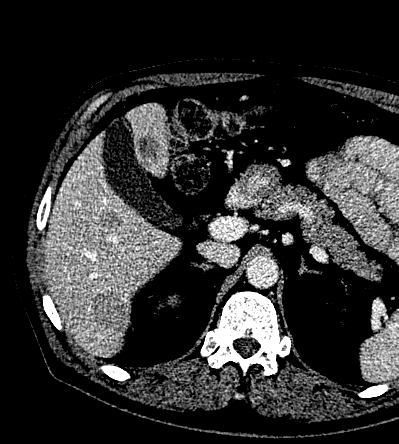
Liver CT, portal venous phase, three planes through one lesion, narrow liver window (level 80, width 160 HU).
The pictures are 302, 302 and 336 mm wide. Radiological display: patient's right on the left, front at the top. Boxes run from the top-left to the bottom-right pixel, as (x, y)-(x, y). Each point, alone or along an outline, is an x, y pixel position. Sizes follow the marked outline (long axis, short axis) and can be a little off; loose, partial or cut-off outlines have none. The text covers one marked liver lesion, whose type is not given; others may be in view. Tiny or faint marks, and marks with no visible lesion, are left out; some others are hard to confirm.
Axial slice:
Hypoattenuating lesion in the right hepatic lobe, about 31 by 25 mm. It is hypoattenuating to the liver parenchyma by about 20 HU (75 versus 95 HU). Its outline runs through (106, 292) (112, 292) (116, 294) (127, 308) (126, 321) (120, 328) (105, 327) (95, 319) (92, 309) (93, 300) (98, 294).
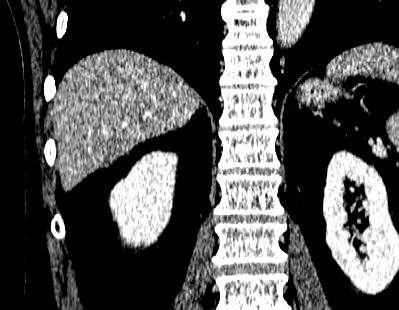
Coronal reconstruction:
Location on the image: (106, 150).
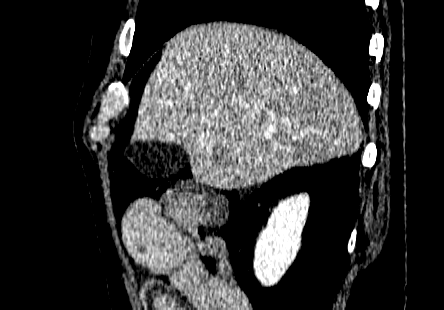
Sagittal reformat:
28 by 21 mm. Outline: (308, 135) (314, 135) (315, 137) (322, 139) (326, 143) (328, 148) (327, 156) (324, 160) (312, 162) (311, 164) (302, 164) (294, 158) (292, 154) (292, 149) (295, 141) (300, 137) (307, 137).
IMPRESSION: Hypoattenuating lesion in the right hepatic lobe.